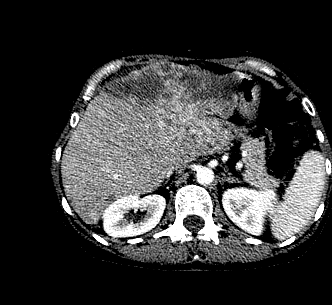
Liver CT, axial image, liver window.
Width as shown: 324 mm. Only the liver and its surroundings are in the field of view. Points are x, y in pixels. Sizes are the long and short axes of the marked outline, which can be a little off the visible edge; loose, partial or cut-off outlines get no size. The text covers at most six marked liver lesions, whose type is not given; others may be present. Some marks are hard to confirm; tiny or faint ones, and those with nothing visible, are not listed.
- Findings: There is a large hypoattenuating mass lesion mainly in the left lobe.
- Appearance: Its attenuation is about 50 HU; the adjacent liver is about 80 HU. Its outline is notched, as when neighboring lesions touch.
- Position: (145, 88).
- Impression: Large hypoattenuating mass lesion mainly in the left lobe on this slice.